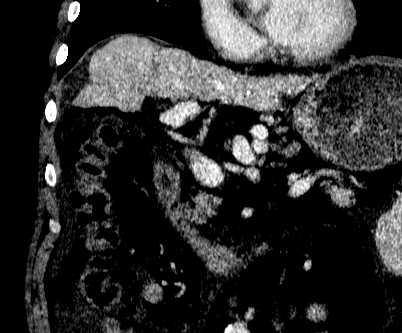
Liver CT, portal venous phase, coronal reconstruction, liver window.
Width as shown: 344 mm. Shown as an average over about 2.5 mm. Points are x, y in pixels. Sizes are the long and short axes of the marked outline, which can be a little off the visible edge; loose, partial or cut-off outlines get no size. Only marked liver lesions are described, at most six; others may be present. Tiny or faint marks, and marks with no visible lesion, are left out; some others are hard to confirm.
Findings: Rounded hypoattenuating focal lesion in the liver, about 12 by 11 mm. Its attenuation is about 15 HU; the adjacent liver is about 100 HU. Position: (284, 98).
IMPRESSION: Rounded hypoattenuating focal lesion in the liver, 1.2 cm on this plane.